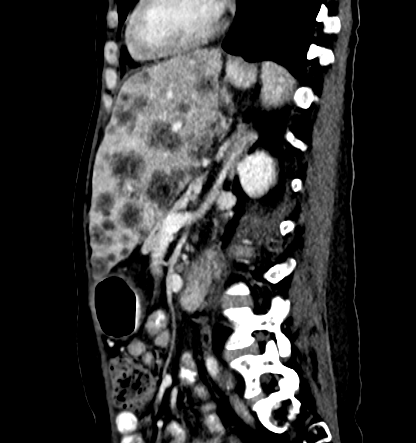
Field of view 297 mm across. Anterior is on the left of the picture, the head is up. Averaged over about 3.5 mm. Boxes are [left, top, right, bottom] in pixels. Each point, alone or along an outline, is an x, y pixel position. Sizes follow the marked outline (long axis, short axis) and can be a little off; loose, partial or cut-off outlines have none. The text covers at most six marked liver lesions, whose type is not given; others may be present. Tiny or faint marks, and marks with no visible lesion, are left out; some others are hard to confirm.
Portal venous abdominal CT, sagittal reconstruction, liver window, W 160 L 90.
There are eight marked areas on this plane; they are parts of four liver lesions. (1a) Large hypoattenuating part mainly in the left lobe, at (116, 210). (1b) Lobulated hypoattenuating part, mainly in the left lobe, at (162, 137). (1c) Hypoattenuating part in the left liver lobe, at (126, 114). (2) Hypoattenuating lesion, 18 by 14 mm, in the liver, outline 197,71 199,71 203,76 211,78 214,85 213,90 205,94 199,93 195,86. (1d) Hypoattenuating, poorly enhancing part in the left liver lobe, at (97, 267). (3) 9 mm hypoattenuating lesion in the left liver lobe, outline 141,71 146,71 148,74 148,79 146,82 140,82 138,80 137,77. Part 1a's attenuation is about 70 HU; the adjacent liver is about 115 HU. It enhances unevenly, from about 40 to 115 HU. It could be a cluster of lesions or two adjacent lesions that have merged.